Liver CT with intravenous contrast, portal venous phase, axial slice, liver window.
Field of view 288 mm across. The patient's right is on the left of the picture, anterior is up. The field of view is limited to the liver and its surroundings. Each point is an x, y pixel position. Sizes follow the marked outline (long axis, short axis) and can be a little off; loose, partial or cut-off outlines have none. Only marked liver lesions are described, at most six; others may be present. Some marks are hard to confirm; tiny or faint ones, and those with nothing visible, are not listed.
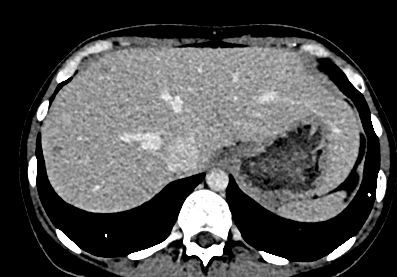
FINDINGS: Hypoattenuating lesion in the right lobe, about 0.6 cm. It lies at (56, 150).
Summary: Hypoattenuating lesion in the right lobe, 6 mm on this slice.